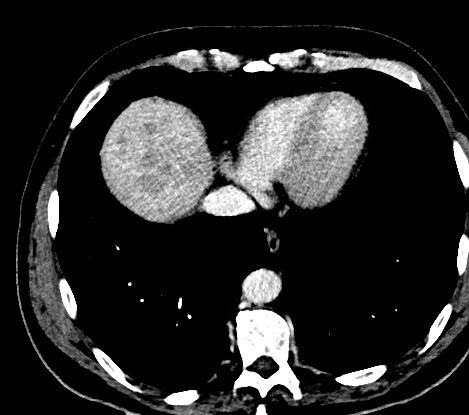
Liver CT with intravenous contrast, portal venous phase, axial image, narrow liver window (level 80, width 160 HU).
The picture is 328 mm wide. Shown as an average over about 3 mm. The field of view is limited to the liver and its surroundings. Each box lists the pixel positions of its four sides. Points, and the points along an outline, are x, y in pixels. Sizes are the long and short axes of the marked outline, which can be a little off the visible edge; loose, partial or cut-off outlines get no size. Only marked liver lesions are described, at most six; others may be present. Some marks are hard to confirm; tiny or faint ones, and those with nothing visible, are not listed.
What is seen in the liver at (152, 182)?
Mildly hypoattenuating lesion in the liver. It is larger on the slices below. It measures about 95 HU against about 110 HU in the liver around it.
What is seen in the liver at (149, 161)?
Rounded hypoattenuating lesion in the liver. This slice passes near its upper end. It measures about 90 HU against about 110 HU in the liver around it.